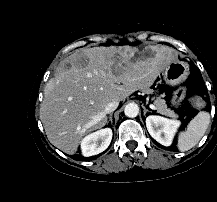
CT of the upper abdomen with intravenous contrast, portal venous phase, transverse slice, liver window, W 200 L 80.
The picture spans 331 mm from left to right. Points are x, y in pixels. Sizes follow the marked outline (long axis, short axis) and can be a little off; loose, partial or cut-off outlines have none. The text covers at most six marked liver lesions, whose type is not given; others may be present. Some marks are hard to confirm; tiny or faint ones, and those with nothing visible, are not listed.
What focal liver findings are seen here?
This slice shows at least two marked liver lesions. (1) Large hypoattenuating lesion, mostly in the left hepatic lobe, at (119, 66). (2) 44 x 26 mm hypoattenuating lesion mostly in the right hepatic lobe, at (79, 60).
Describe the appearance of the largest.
Lesion 1's attenuation is about 70 HU; the adjacent liver is about 90 HU. It could be a cluster of lesions or two adjacent lesions that have merged.